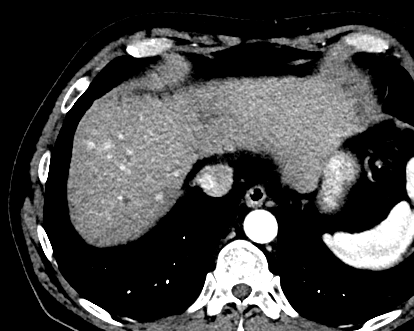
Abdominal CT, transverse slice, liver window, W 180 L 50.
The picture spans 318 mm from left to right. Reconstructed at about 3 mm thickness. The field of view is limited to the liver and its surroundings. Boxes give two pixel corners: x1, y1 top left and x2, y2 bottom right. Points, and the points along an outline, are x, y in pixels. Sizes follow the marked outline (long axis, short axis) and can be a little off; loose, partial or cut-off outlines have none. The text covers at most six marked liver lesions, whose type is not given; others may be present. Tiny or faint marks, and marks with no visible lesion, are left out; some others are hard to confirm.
FINDINGS: A hypoattenuating focal lesion is seen in the right hepatic lobe; it measures about 6 mm on this slice. At this size it is too small to characterize. Its bounding box is x1=123 y1=196 x2=130 y2=203.
Conclusion: Hypoattenuating focal lesion in the right hepatic lobe, up to 6 mm here.